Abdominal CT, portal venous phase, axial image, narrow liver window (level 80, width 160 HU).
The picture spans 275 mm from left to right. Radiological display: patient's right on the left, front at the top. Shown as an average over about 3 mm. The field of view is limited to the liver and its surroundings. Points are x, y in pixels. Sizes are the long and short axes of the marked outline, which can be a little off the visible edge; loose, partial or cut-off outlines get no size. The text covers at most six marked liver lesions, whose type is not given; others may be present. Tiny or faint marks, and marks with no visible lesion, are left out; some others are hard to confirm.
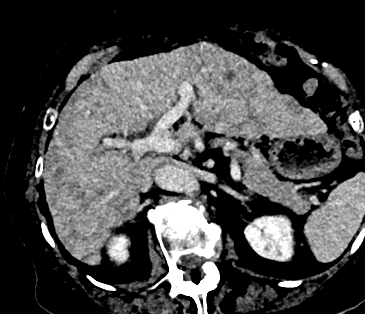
Description: A rounded hypoattenuating, poorly enhancing focal lesion is seen in the left hepatic lobe; it measures about 10 by 8 mm on this slice. Its attenuation is about 50 HU; the adjacent liver is about 90 HU. Position: (229, 75).
Conclusion: Rounded hypoattenuating, poorly enhancing focal lesion in the left hepatic lobe, 1.0 cm on this slice.